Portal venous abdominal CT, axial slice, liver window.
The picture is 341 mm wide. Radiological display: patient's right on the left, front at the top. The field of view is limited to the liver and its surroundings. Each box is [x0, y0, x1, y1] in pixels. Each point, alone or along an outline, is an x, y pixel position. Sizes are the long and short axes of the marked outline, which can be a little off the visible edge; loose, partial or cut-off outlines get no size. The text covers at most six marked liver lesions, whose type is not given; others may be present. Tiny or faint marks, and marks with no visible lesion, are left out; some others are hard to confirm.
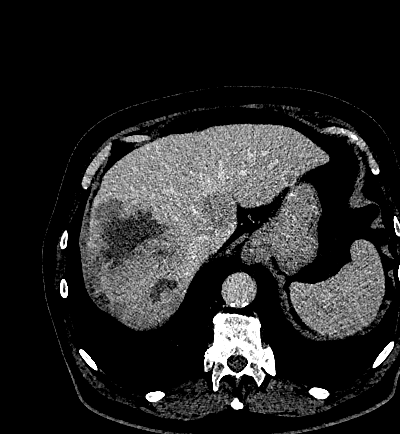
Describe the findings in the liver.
Two marked liver lesions are seen on this slice. (1) Oval hypoattenuating lesion, 11.7 x 8.3 cm, mostly in the right hepatic lobe, subcapsular, within [86, 199, 185, 328]. (2) Rounded hypoattenuating lesion, 3.4 x 3.1 cm, mostly in the left hepatic lobe, within [202, 193, 235, 229].
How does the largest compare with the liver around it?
Lesion 1's attenuation is about 70 HU; the adjacent liver is about 100 HU. It is partially enhancing, ranging from about 25 to 100 HU.